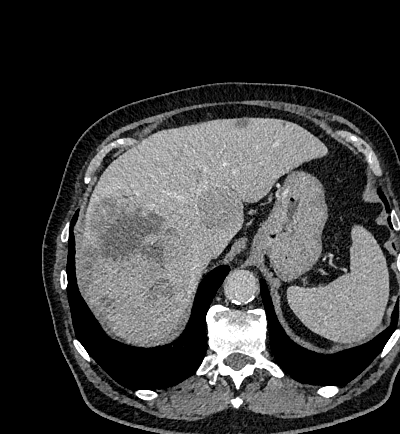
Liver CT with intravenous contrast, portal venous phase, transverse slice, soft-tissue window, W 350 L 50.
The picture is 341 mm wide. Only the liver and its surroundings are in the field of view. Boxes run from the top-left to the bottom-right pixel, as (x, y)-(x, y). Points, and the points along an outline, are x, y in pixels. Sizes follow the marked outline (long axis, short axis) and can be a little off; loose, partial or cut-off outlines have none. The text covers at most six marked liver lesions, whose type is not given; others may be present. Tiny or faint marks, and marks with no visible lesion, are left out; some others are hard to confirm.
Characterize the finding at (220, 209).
Round hypoattenuating lesion mostly in the left hepatic lobe, about 43 x 38 mm. It is hypoattenuating to the liver parenchyma by about 20 HU (75 versus 95 HU).
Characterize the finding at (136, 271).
Oval hypoattenuating mass lesion mainly in the right lobe, about 129 x 89 mm. It measures about 70 HU against about 95 HU in the liver around it. It enhances only in part, measuring from about 20 to 100 HU.
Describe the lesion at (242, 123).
Hypoattenuating lesion in the left lobe, subcapsular, about 12 x 10 mm. It measures about 40 HU against about 105 HU in the liver around it. Its margin is well defined.